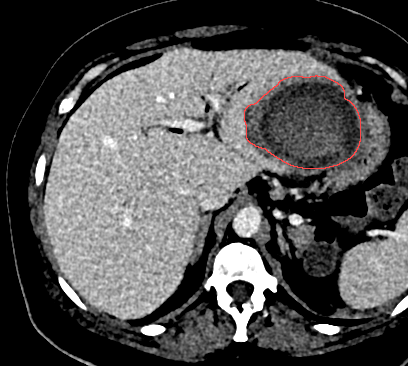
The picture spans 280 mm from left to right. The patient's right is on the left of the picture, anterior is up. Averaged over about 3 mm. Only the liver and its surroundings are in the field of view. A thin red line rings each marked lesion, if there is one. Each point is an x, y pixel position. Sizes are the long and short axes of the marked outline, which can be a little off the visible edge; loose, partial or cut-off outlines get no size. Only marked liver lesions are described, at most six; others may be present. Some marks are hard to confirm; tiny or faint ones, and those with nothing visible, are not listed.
Portal venous abdominal CT, transverse slice, liver window, W 160 L 90.
{"findings": "A poorly enhancing, hypoattenuating lesion is seen mostly in the left hepatic lobe; it measures about 8.1 x 6.4 cm on this slice.", "appearance": "It is hypoattenuating to the liver parenchyma by about 55 HU (55 versus 110 HU).", "impression": "Poorly enhancing, hypoattenuating lesion mostly in the left hepatic lobe, up to 8.1 cm here."}